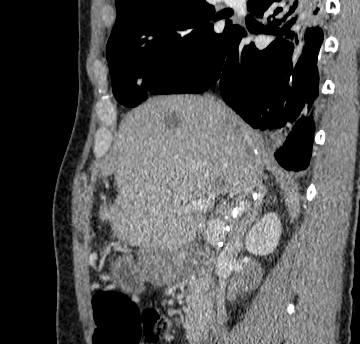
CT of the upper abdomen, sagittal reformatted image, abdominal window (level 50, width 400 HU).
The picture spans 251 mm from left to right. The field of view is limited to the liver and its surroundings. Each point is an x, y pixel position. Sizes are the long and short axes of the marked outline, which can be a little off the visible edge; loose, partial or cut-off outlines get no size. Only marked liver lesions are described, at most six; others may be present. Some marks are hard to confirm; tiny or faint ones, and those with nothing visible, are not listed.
Description: Three marked liver lesions are seen on this plane. (1) 15 by 13 mm round hypoattenuating lesion in the liver, at (170, 119). (2) Hypoattenuating focal lesion, 13 by 10 mm, in the right hepatic lobe, at (220, 182). (3) Hypoattenuating focal lesion in the right hepatic lobe, toward the back, at (236, 128). This plane passes near its edge. Lesion 1 is hypoattenuating to the liver parenchyma by about 45 HU (35 versus 80 HU).
IMPRESSION: Multiple liver lesions. All are hypoattenuating to the liver.